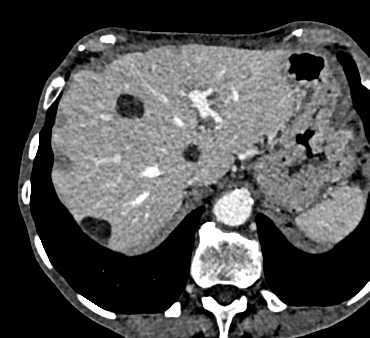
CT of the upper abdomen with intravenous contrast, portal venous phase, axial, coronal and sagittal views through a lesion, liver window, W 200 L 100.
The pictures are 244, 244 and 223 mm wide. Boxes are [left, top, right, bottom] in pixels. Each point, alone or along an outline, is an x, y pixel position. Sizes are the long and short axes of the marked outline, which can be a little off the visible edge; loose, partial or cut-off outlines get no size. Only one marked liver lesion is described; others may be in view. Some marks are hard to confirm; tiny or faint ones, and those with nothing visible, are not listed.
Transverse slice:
There is a hypoattenuating focal lesion in the liver, measuring about 19 x 15 mm. Its attenuation is about 30 HU; the adjacent liver is about 120 HU. Its margin is well defined. Its outline runs through 122,95 130,95 140,100 142,103 143,113 140,116 134,117 126,117 121,115 117,110 117,103 119,97.
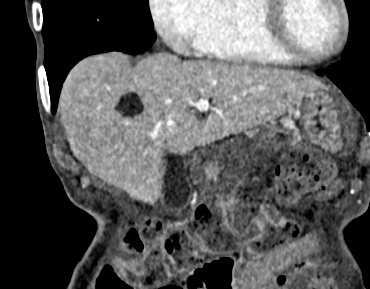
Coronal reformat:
18 x 17 mm. Its outline runs through 129,92 134,92 138,95 142,103 142,110 140,113 131,117 122,116 117,110 117,105 120,98 122,95 128,94.
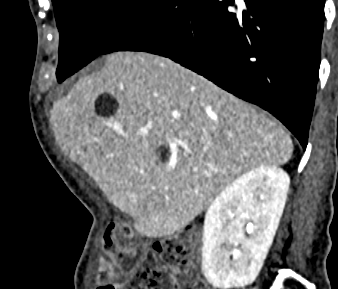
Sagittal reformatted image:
17 x 16 mm. Its outline runs through 105,92 106,94 112,95 117,101 115,113 112,116 107,117 99,116 95,107 95,103 99,95 104,94.
Conclusion: The lesion has a longest axial diameter of 19 mm over all slices, spans 17 mm from top to bottom and holds about 2.3 mL.